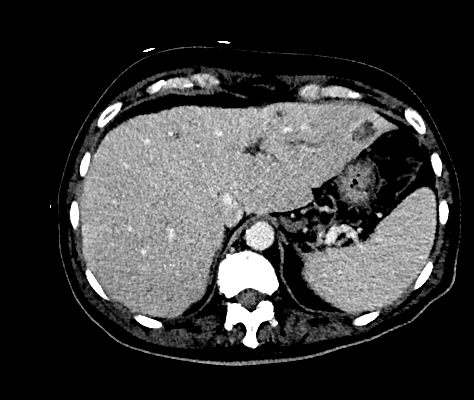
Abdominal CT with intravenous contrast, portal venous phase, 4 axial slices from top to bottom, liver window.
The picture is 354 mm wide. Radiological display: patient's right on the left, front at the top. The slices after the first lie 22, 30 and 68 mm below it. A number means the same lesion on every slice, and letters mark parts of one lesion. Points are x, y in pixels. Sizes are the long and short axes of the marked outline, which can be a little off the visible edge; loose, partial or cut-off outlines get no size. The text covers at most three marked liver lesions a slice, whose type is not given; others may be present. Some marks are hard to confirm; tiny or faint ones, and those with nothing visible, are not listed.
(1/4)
(1) This slice shows a poorly enhancing, hypoattenuating lesion in the left liver lobe, about 19 x 16 mm. Its attenuation is about 60 HU; the adjacent liver is about 95 HU.
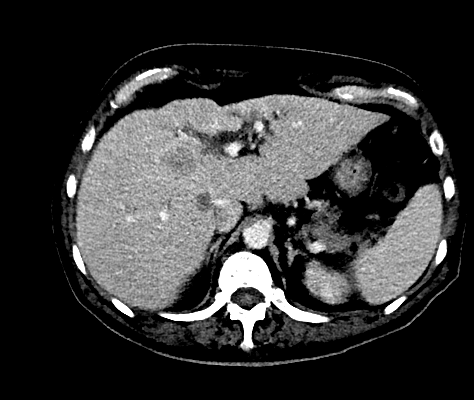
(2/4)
Two focal liver lesions are marked on this slice. (2) 26 x 20 mm hypoattenuating lesion in the liver, at (180, 161). (3) Round hypoattenuating lesion, 14 x 12 mm, in the liver, at (203, 200). Lesion 2 measures about 85 HU against about 105 HU in the liver around it.
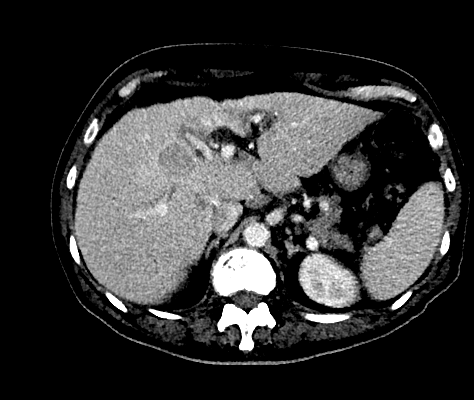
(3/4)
Two focal liver lesions are marked on this slice. (2) 28 x 22 mm mildly hypoattenuating lesion in the liver, at (175, 159). (3) Hypoattenuating lesion in the liver, at (202, 203). Lesion 2 measures about 90 HU against about 105 HU in the liver around it.
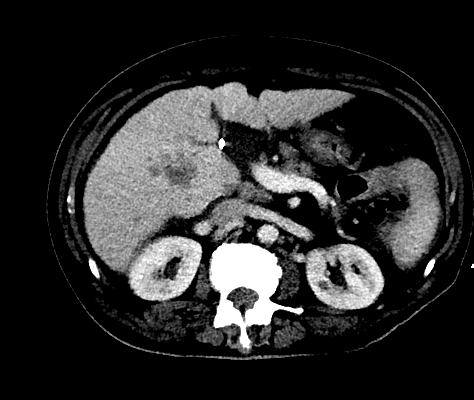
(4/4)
(4) There is an oval hypoattenuating lesion in the liver, measuring about 36 x 25 mm. Its attenuation is about 70 HU; the adjacent liver is about 100 HU.
Conclusion: Four marked liver lesions are seen on these slices. The largest spans 36 mm transverse, 26 mm anteroposterior and 30 mm craniocaudal, volume about 12 mL.